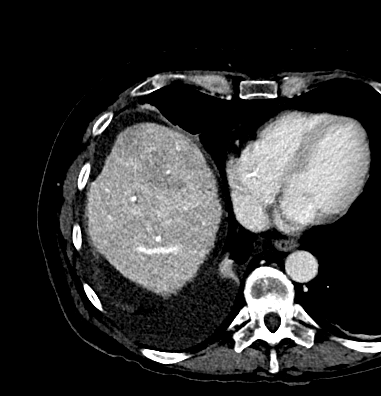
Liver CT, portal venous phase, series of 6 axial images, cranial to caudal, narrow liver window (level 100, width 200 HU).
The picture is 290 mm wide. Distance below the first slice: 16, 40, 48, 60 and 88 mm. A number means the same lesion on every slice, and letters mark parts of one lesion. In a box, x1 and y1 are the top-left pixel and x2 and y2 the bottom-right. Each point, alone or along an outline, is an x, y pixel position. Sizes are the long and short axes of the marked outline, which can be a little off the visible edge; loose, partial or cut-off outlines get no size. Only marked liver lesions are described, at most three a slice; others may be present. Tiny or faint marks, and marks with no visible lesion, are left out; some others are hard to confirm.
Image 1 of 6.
(1) Large heterogeneously enhancing mass mostly in the right hepatic lobe. Its outline is notched, as when neighboring lesions touch. Location on the image: (165, 167).
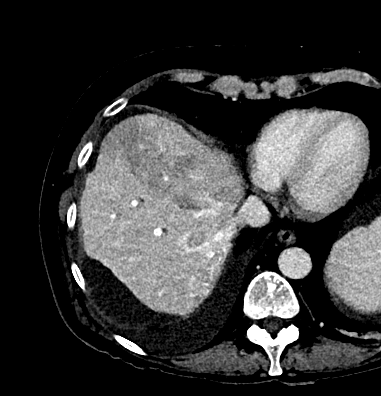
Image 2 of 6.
Two marked liver lesions are seen on this slice. (1) Large faintly hypoattenuating lesion, mainly in the right lobe, at (147, 150). (2) Hypoattenuating lesion, in the right hepatic lobe, at (192, 241). This slice passes near its upper end. Lesion 1 is hypoattenuating to the liver parenchyma by about 15 HU (110 versus 125 HU).
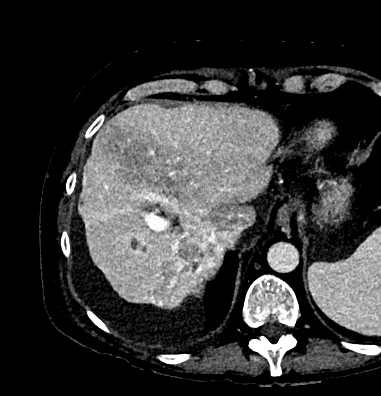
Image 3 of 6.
This slice shows at least three marked liver lesions. (1) Large hypoattenuating lesion mostly in the right hepatic lobe, at (139, 161). (2) Hypoattenuating lesion in the right lobe, toward the back, at (197, 251). (3) Hypoattenuating lesion, 8 mm, in the right hepatic lobe, within x1=130 y1=238 x2=139 y2=248. Lesion 3 is too small to characterize. Lesion 1 measures about 105 HU against about 125 HU in the liver around it.
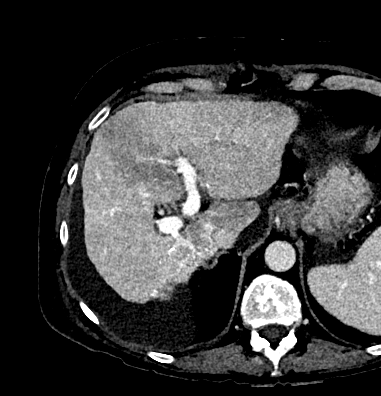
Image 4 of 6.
Two marked liver lesions are seen on this slice. (1) Large faintly hypoattenuating lesion, mostly in the right hepatic lobe, at (135, 161). (2) Hypoattenuating lesion in the right hepatic lobe, at (202, 245). It is larger on the slices above. Lesion 1's attenuation is about 105 HU; the adjacent liver is about 120 HU. It could be a cluster of lesions or two adjacent lesions that have merged.
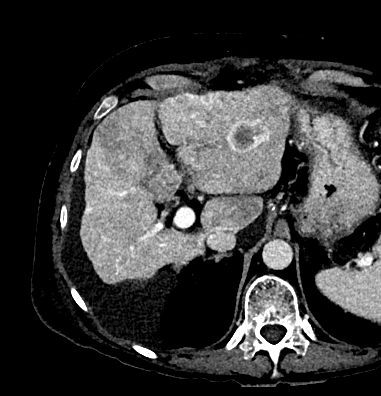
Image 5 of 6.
There are three marked areas on this slice; they are parts of two liver lesions. (1a) Hypoattenuating part, mainly in the right lobe, at (154, 178). (1b) Hypoattenuating part, in the right lobe, anteriorly, at (109, 134). (4) Hypoattenuating lesion in the left liver lobe, at (244, 136). Part 1a is hypoattenuating to the liver parenchyma by about 20 HU (100 versus 120 HU).
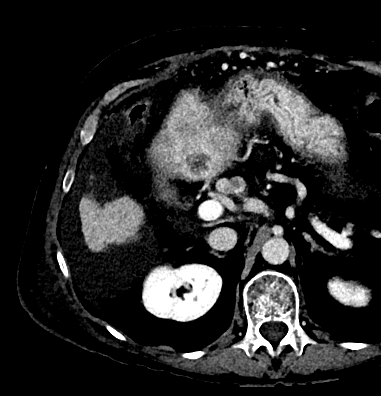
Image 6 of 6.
(5) A round hypoattenuating lesion is seen in the liver; it measures about 16 by 14 mm on this slice. It measures about 70 HU against about 130 HU in the liver around it. Position: x1=188 y1=155 x2=208 y2=173.
Conclusion: Five marked liver lesions are seen on these slices in both lobes.